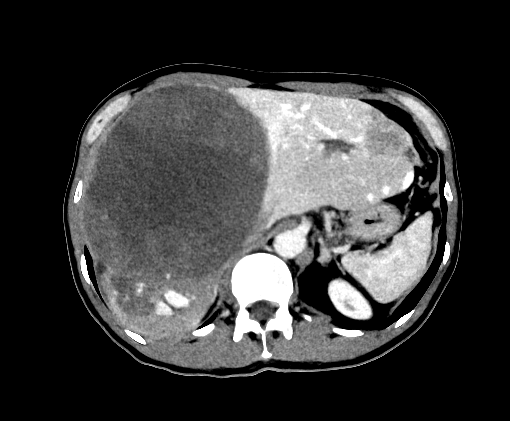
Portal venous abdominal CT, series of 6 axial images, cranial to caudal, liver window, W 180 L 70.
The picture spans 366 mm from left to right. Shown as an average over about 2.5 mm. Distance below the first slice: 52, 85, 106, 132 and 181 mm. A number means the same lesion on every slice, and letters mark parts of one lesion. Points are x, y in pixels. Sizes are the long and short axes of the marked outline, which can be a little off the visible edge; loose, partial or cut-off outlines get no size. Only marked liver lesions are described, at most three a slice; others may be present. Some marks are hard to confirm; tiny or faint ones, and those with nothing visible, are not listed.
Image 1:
This slice shows three marked liver lesions. (1) 17.0 x 12.8 cm oval poorly enhancing, hypoattenuating lesion in the liver, at (177, 189). (2) Hypoattenuating mass, 3.9 x 2.7 cm, in the left liver lobe, at (382, 137). (3) Hypoattenuating, poorly enhancing lesion in the left lobe, at (334, 145). Lesion 1 is hypoattenuating to the liver parenchyma by about 45 HU (40 versus 85 HU).
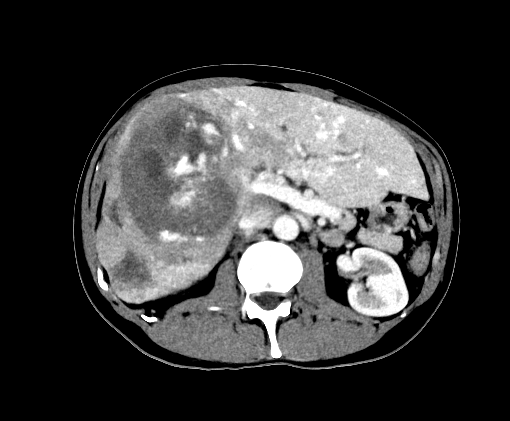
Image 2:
Three marked liver lesions are seen on this slice. (1) Large hypoattenuating mass lesion, mainly in the right lobe, at (172, 200). (4) Hypoattenuating, poorly enhancing lesion, 3.0 x 2.6 cm, in the right lobe, at (132, 271). (5) Faintly hypoattenuating mass lesion mainly in the left lobe, at (259, 139). It is larger on the slices above. Lesion 1 is hypoattenuating to the liver parenchyma by about 35 HU (60 versus 95 HU). It enhances unevenly, from about 40 to 120 HU.
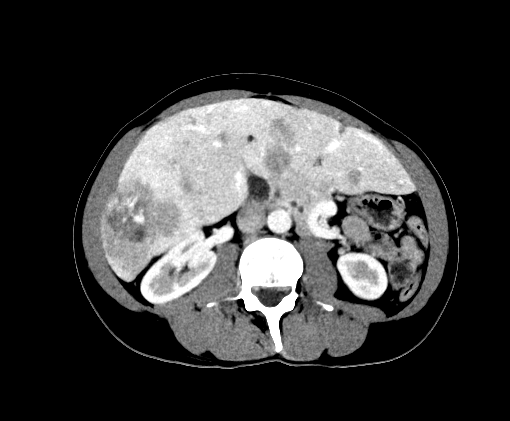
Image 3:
Five focal liver lesions are marked on this slice. (6) Hypoattenuating lesion, 5.3 x 4.2 cm, in the right hepatic lobe, at (134, 214). (7) Hypoattenuating mass, 4.1 x 1.9 cm overall, mostly in the left hepatic lobe, at (278, 159). (8) 1.1 x 1.0 cm round hypoattenuating focal lesion in the left hepatic lobe, at (354, 176). Lesion 6's attenuation is about 90 HU; the adjacent liver is about 110 HU. It enhances unevenly, from about 60 to 120 HU.
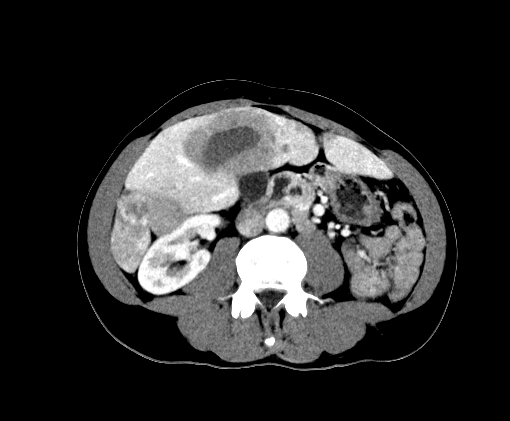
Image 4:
Three focal liver lesions are marked on this slice. (9) Lesion, 6.7 x 4.4 cm, in the liver, at (253, 147). (6) Mass, in the right liver lobe, at (140, 212). (10) 0.4 cm lesion in the left liver lobe, at (284, 148). At this size, lesion 10 is too small to characterize. Lesion 9 shows heterogeneous contrast enhancement, from about 40 to 95 HU.
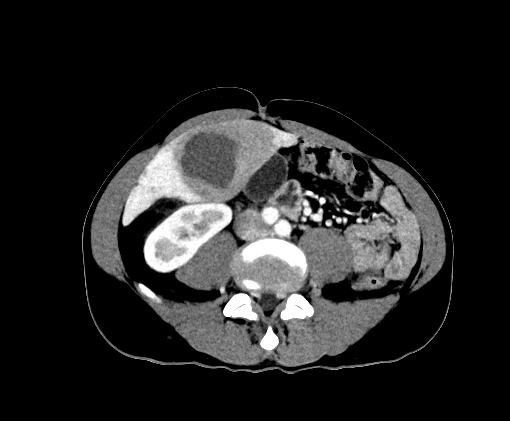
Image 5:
(9) This slice shows a large poorly enhancing, hypoattenuating lesion in the liver. It is hypoattenuating to the liver parenchyma by about 30 HU (50 versus 80 HU). It lies at (209, 161).
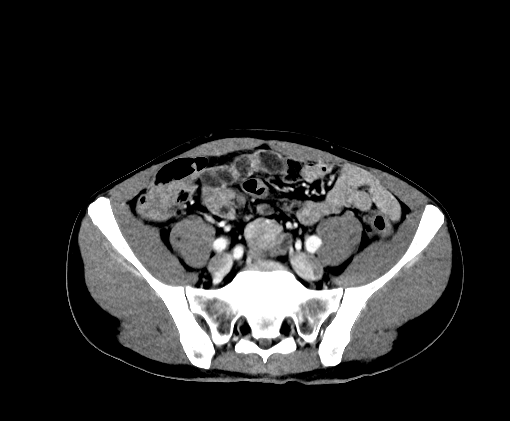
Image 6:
No marked lesion here.
Impression: The scan holds more than 15 marked liver lesions in both lobes.